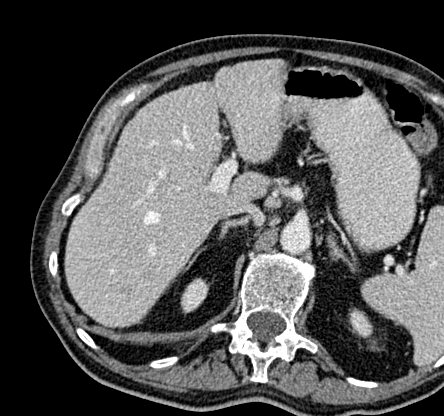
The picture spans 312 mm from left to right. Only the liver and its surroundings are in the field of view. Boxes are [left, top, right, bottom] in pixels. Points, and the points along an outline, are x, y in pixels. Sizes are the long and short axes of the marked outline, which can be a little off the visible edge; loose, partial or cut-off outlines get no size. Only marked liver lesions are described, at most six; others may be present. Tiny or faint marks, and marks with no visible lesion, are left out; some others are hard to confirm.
CT abdomen with intravenous contrast, portal venous phase, transverse slice, soft-tissue window.
- Findings: Hypoattenuating lesion in the right lobe, about 8 by 6 mm.
- Position: It lies within [121, 286, 131, 293].
- Impression: Hypoattenuating lesion in the right lobe, 8 mm on this slice.